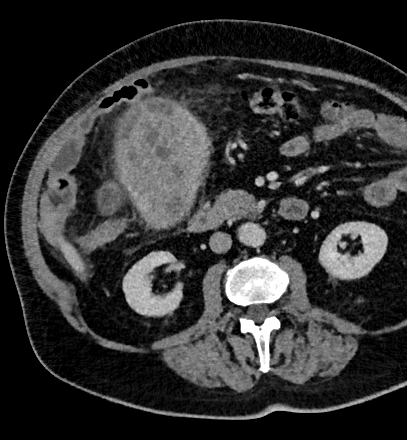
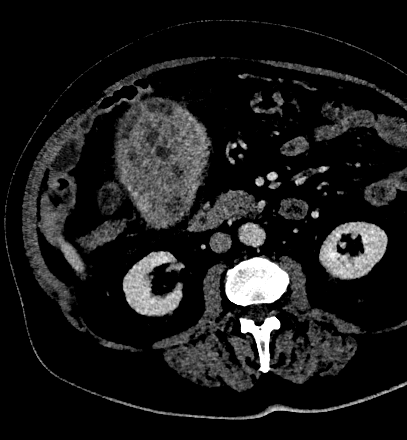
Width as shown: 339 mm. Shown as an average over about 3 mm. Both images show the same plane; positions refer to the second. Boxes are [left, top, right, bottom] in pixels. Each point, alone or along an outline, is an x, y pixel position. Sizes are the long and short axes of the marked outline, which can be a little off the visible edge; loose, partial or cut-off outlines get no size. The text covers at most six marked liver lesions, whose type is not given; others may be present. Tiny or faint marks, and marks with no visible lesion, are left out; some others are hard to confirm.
Portal venous abdominal CT, axial image, shown in an abdominal window and a narrow liver window.
On this image: Oval lesion in the liver, about 105 by 75 mm. It enhances only in part, measuring from about 30 to 90 HU. Its edge follows 149,99 158,99 168,102 184,111 198,127 205,146 205,159 201,176 190,201 179,216 163,224 151,224 144,221 136,198 131,190 119,179 116,167 116,141 119,134 118,124 131,109 140,108 142,110 144,103.
Conclusion: Oval lesion in the liver, 10.5 cm on this slice.